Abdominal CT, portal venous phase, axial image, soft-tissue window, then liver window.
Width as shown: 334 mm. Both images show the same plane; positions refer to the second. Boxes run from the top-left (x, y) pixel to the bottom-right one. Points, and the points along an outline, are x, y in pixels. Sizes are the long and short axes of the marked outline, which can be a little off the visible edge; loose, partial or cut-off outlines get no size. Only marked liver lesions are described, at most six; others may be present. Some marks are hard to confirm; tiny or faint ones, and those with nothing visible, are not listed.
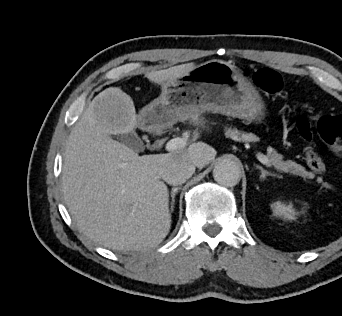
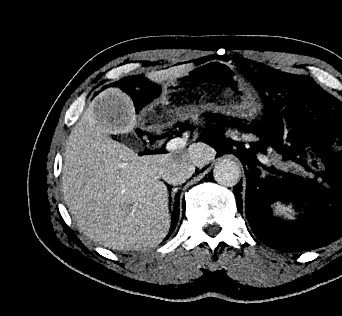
Description: Rounded slightly hypoattenuating mass lesion in the right lobe, subcapsular, about 4.1 x 3.7 cm. It measures about 65 HU against about 80 HU in the liver around it. Position: (92, 93) to (131, 129).
Conclusion: Rounded slightly hypoattenuating mass lesion, 4.1 cm, in the right lobe.